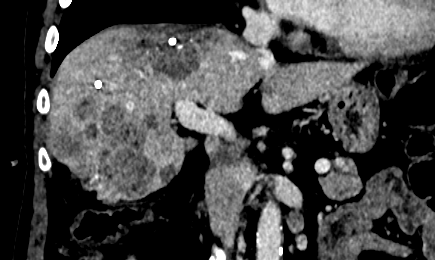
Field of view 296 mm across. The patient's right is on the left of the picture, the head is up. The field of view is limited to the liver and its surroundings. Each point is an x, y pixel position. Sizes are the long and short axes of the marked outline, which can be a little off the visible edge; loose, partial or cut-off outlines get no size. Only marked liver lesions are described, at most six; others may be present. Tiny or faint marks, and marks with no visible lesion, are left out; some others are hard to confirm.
CT of the liver, portal venous phase, coronal reformat, liver window, W 200 L 100.
Description: Three marked liver lesions are seen on this plane. (1) Large hypoattenuating mass lesion in the right hepatic lobe, abutting the liver capsule, at (112, 153). (2) Large hypoattenuating mass lesion in the liver, subcapsular, at (174, 50). (3) Round hypoattenuating lesion, in the liver, at (268, 90). This plane passes near its edge. Lesion 1 measures about 85 HU against about 110 HU in the liver around it. It enhances unevenly, from about 55 to 115 HU. It may consist of adjoining lesions.
Conclusion: Multiple liver lesions. All are hypoattenuating to the liver.